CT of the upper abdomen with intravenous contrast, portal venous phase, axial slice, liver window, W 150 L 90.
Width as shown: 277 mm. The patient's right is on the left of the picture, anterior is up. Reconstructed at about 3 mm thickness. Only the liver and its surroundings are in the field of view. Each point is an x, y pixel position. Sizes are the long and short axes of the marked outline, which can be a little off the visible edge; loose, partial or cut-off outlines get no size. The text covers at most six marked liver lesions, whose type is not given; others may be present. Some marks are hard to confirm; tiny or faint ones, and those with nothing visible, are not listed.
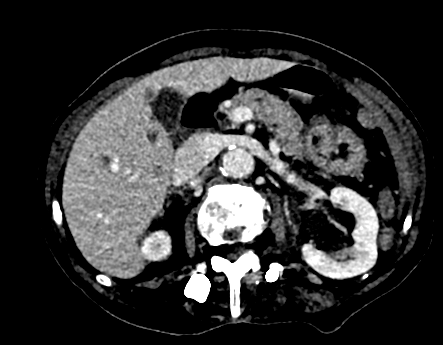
- Findings: At least three marked liver lesions are seen on this slice. (1) Hypoattenuating focal lesion, 0.9 x 0.7 cm, in the liver, at (152, 135). (2) Hypoattenuating lesion in the right hepatic lobe, at (106, 160). This slice passes near its upper end. (3) 0.4 cm hypoattenuating focal lesion in the liver, at (150, 94). Lesion 3 is too small to characterize.
- Impression: Multiple liver lesions, up to 9 mm here. All are hypoattenuating to the liver.